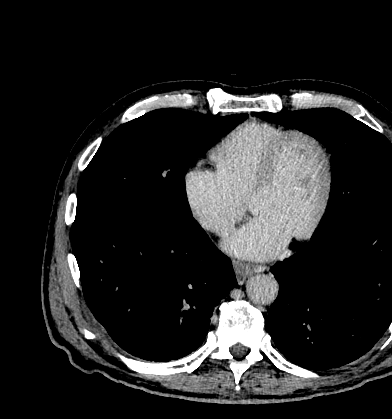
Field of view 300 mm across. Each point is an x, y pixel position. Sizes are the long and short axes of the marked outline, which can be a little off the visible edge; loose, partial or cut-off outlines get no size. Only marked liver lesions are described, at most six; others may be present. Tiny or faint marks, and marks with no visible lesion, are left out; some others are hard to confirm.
CT abdomen, transverse slice, liver window, W 180 L 60.
Description: No marked lesion here.